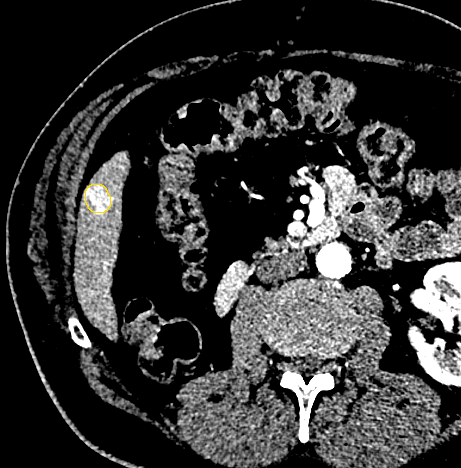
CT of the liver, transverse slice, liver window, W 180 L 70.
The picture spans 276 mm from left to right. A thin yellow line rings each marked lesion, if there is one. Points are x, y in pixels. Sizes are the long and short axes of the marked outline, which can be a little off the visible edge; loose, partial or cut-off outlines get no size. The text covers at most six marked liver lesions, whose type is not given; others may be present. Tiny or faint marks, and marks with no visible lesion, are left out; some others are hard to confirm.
FINDINGS: A hyperattenuating lesion is seen in the right hepatic lobe, subcapsular; it measures about 17 x 14 mm on this slice. Its attenuation is about 150 HU; the adjacent liver is about 90 HU.
Summary: Hyperattenuating lesion, 1.7 cm, in the right hepatic lobe.